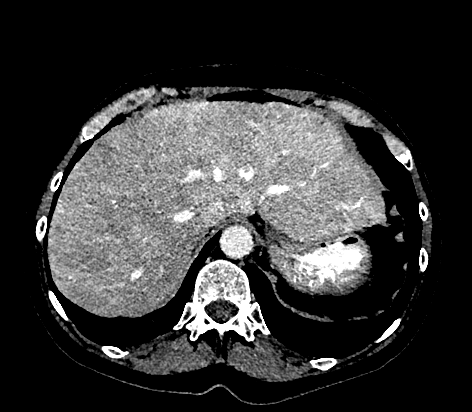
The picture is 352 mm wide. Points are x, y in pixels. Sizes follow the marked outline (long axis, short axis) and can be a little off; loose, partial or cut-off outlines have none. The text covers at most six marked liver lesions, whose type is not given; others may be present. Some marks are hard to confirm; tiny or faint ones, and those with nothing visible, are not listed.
Abdominal CT, portal venous phase, axial image, liver window, W 160 L 80.
Findings: Hypoattenuating focal lesion in the liver. It is hypoattenuating to the liver parenchyma by about 20 HU (85 versus 105 HU). Position: (231, 198).
IMPRESSION: Hypoattenuating focal lesion in the liver.